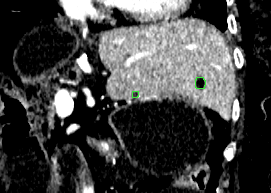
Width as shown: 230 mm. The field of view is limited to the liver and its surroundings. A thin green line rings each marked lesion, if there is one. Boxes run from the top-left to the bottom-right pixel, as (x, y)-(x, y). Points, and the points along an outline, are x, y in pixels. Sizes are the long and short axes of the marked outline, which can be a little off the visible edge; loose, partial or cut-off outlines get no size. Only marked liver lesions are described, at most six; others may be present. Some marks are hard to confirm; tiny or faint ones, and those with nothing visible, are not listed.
Liver CT, coronal reformat, liver window.
Description: Two focal liver lesions are marked on this plane. (1) Hypoattenuating lesion, 9 mm, in the liver, at (200, 83). (2) 5 mm hypoattenuating focal lesion in the liver, at (135, 94). Lesion 2 is too small to characterize.
Conclusion: Multiple liver lesions, up to 9 mm here.